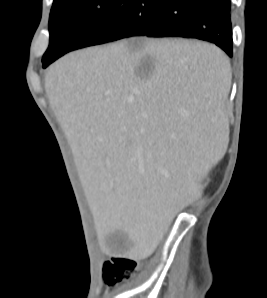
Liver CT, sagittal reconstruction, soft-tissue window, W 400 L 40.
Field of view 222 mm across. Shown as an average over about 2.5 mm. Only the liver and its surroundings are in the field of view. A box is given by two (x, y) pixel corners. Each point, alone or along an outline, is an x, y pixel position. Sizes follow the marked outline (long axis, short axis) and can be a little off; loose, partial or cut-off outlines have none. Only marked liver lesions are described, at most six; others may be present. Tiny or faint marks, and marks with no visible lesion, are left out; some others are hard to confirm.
Findings: Three focal liver lesions are marked on this plane. (1) Hypoattenuating focal lesion, 2.5 x 2.1 cm, in the right lobe, outline (117, 229) (124, 231) (127, 234) (128, 238) (133, 242) (133, 245) (129, 250) (124, 253) (112, 253) (104, 245) (104, 237) (111, 231). (2) 2.2 x 1.7 cm ovoid hypoattenuating lesion in the right hepatic lobe, outline (145, 54) (152, 55) (155, 58) (155, 68) (153, 74) (148, 79) (140, 79) (135, 75) (134, 70) (139, 59). (3) 1.8 x 1.4 cm ovoid hypoattenuating lesion in the right hepatic lobe, subcapsular, outline (134, 37) (142, 37) (145, 42) (144, 47) (140, 51) (134, 53) (128, 53) (125, 47) (126, 43) (128, 40) (133, 39). Lesion 1's attenuation is about 50 HU; the adjacent liver is about 100 HU.
Impression: Three liver lesions in the right lobe, the largest 2.5 cm on this plane. All are hypoattenuating to the liver.